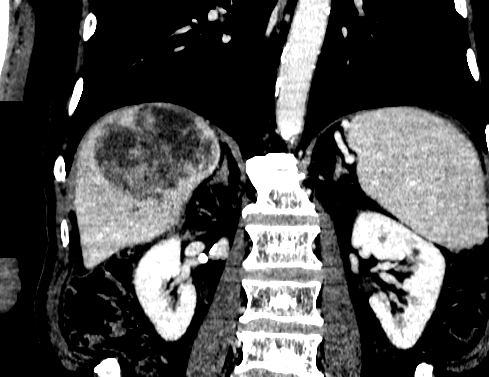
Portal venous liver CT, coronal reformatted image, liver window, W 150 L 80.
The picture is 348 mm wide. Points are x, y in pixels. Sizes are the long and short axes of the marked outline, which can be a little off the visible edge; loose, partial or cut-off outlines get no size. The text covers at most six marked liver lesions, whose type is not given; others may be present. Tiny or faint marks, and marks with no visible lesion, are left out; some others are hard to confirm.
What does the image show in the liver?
Hypoattenuating lesion in the right hepatic lobe, subcapsular, about 8.7 x 6.9 cm.
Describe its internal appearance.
Its attenuation is about 50 HU; the adjacent liver is about 105 HU. It enhances only in part, measuring from about 20 to 85 HU.